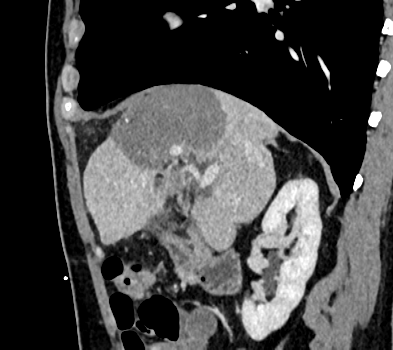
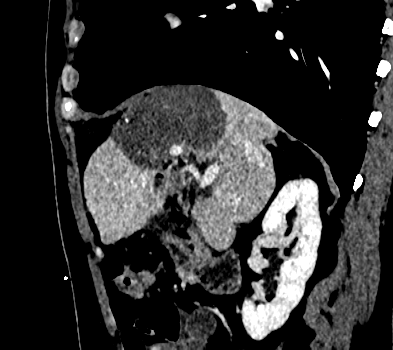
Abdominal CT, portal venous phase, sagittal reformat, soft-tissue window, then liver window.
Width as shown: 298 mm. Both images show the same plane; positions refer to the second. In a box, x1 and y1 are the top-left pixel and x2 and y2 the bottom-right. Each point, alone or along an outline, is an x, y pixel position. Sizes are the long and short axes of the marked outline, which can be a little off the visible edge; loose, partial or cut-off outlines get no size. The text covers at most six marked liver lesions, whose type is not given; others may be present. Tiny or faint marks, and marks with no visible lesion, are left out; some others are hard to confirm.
Description: A hypoattenuating, poorly enhancing lesion is seen in the liver, subcapsular; it measures about 86 x 49 mm on this plane. It measures about 50 HU against about 105 HU in the liver around it. Its margin is well defined. Its edge follows 181,84 202,86 214,92 225,116 223,134 208,147 173,143 166,150 159,167 141,167 134,163 116,143 114,137 117,128 121,124 128,123 135,111 152,102 161,88.
Impression: Hypoattenuating, poorly enhancing lesion in the liver, 8.6 cm on this plane.